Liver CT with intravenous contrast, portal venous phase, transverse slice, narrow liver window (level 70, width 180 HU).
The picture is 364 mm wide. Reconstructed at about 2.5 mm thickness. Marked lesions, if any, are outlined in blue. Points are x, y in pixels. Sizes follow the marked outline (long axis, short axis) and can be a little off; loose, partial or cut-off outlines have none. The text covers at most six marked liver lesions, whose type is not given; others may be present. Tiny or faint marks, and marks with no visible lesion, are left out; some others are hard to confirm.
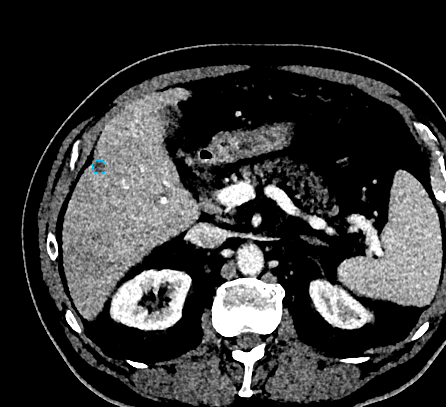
There is a hypoattenuating focal lesion in the right liver lobe, measuring about 11 by 10 mm. It measures about 35 HU against about 85 HU in the liver around it.